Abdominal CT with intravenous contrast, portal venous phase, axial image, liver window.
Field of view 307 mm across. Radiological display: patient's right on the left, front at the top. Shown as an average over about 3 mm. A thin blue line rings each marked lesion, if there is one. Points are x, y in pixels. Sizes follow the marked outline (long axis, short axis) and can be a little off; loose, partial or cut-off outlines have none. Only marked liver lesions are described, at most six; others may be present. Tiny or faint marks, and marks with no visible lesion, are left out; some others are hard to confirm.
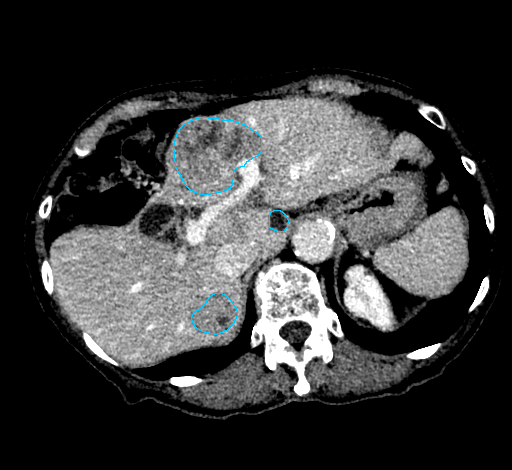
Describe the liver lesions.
Three focal liver lesions are marked on this slice. (1) Round hypoattenuating lesion, 5.3 x 4.6 cm, in the liver, at (207, 151). (2) Round lesion with heterogeneous contrast enhancement, 2.7 x 2.3 cm, mainly in the right lobe, at (218, 314). (3) 1.3 x 1.1 cm round hypoattenuating lesion in the liver, at (278, 221).
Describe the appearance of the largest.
Lesion 1 measures about 90 HU against about 110 HU in the liver around it. It enhances unevenly, from about 50 to 120 HU.